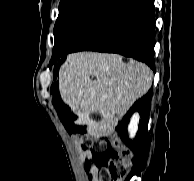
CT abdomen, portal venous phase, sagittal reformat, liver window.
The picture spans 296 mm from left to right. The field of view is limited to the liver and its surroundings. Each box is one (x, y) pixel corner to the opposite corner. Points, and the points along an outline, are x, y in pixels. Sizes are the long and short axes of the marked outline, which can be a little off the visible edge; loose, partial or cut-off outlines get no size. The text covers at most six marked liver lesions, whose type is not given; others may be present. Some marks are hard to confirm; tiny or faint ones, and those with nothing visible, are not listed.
- Findings: Five marked liver lesions are seen on this plane. (1) Hypoattenuating, poorly enhancing lesion, 2.2 x 1.5 cm, in the right hepatic lobe, outline 91,112 98,112 100,113 102,116 101,120 99,121 93,120 93,119 89,116 89,114. (2) Faintly hypoattenuating lesion, in the right hepatic lobe, at (77, 109). This plane passes near its edge. (3) 1.2 x 1.1 cm rounded hypoattenuating lesion in the right lobe, toward the back, subcapsular, outline 124,56 126,56 126,57 128,58 128,62 123,62 122,61 122,58 123,58. (4) Oval hypoattenuating, poorly enhancing lesion, 1.1 x 0.7 cm, in the right liver lobe, outline 91,75 92,76 95,76 96,77 96,79 91,79 90,78 90,76. (5) Hypoattenuating focal lesion, 0.5 cm, in the right hepatic lobe, outline 115,114 117,114 117,116 115,116. At this size, lesion 5 is too small to characterize.
- Appearance: Lesion 1's attenuation is about 40 HU; the adjacent liver is about 95 HU.
- Impression: Five liver lesions in the right lobe on this plane. All are hypoattenuating to the liver.